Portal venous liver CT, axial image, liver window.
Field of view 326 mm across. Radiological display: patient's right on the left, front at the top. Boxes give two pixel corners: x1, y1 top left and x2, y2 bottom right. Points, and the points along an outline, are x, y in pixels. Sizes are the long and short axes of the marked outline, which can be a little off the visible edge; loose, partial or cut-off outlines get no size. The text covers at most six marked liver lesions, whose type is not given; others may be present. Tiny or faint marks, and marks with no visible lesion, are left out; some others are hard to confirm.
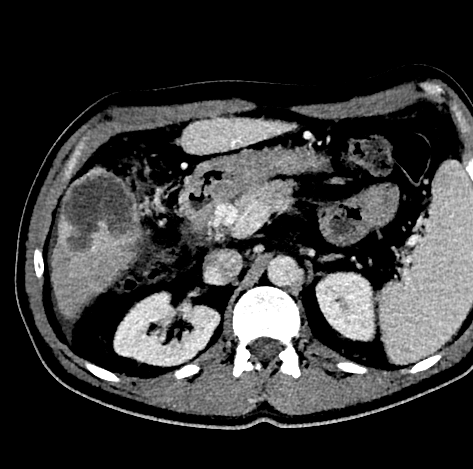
Description: This slice shows a hypoattenuating lesion in the right hepatic lobe. This slice passes near its lower end. Its attenuation is about 25 HU; the adjacent liver is about 70 HU. It lies at (98, 203).
IMPRESSION: Hypoattenuating lesion in the right hepatic lobe.